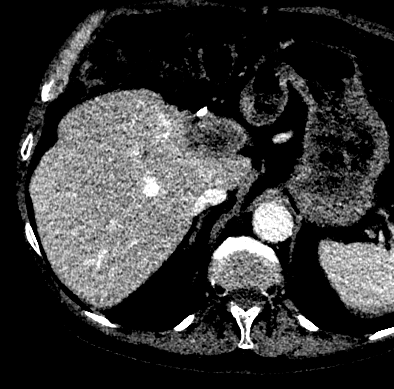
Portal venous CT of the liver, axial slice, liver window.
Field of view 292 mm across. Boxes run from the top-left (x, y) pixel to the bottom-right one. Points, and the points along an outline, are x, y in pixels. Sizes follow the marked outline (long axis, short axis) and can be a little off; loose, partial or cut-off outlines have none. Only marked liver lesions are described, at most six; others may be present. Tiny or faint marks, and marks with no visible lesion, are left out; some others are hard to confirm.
There is a poorly enhancing, hypoattenuating lesion mainly in the left lobe. Its attenuation is about 55 HU; the adjacent liver is about 100 HU. Location on the image: (219, 139).